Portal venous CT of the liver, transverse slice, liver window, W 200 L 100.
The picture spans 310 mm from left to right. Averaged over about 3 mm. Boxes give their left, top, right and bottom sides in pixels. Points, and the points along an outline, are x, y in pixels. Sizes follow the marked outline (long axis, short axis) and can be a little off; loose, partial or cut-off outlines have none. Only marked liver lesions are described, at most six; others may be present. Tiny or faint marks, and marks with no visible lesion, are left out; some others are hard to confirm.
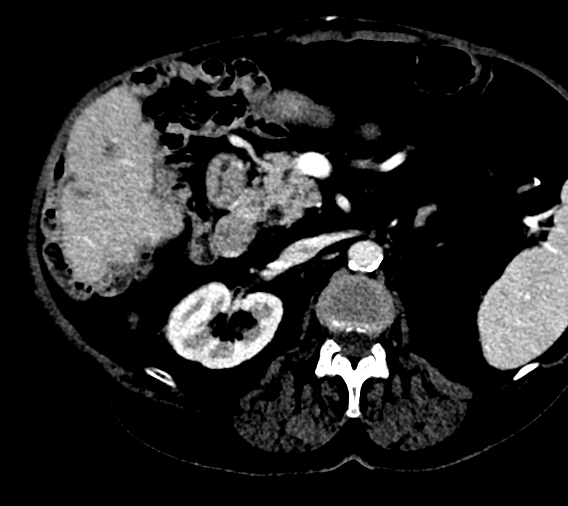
Findings: Hypoattenuating focal lesion in the right hepatic lobe. Position: (109, 149).
Impression: Hypoattenuating focal lesion in the right hepatic lobe.